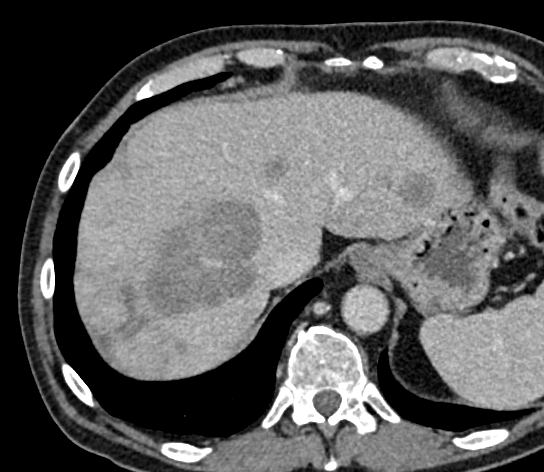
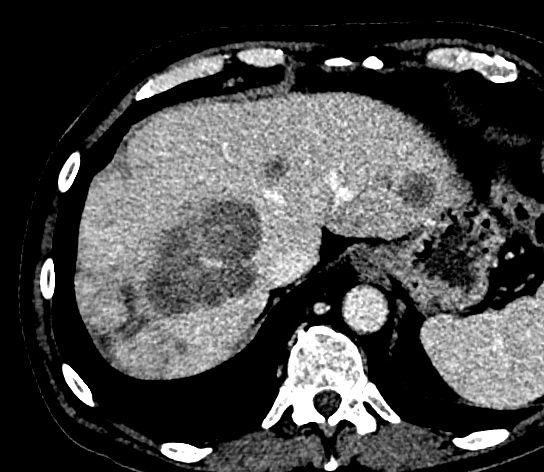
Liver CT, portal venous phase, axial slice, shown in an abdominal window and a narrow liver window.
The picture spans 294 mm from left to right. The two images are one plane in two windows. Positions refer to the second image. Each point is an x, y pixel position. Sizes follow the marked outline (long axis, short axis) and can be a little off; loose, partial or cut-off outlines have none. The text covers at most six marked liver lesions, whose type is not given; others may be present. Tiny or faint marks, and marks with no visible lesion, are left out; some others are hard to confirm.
FINDINGS: This slice shows at least five marked areas, which belong to at least three liver lesions. (1a) Hypoattenuating, poorly enhancing part, 8.8 x 5.2 cm, mostly in the right hepatic lobe, at (204, 260). (2) Round poorly enhancing, hypoattenuating focal lesion, 2.1 x 2.0 cm, in the left hepatic lobe, at (417, 190). (3) Rounded hypoattenuating lesion, 1.3 x 1.2 cm, in the left lobe, at (274, 169). (1b) Poorly enhancing, hypoattenuating part in the right liver lobe, toward the back, at (130, 330). (1c) 0.7 cm hypoattenuating part in the right liver lobe, toward the back, at (181, 348). Part 1a is hypoattenuating to the liver parenchyma by about 40 HU (60 versus 100 HU).
Impression: Multiple liver lesions in both lobes, up to 8.8 cm here. All are hypoattenuating to the liver.